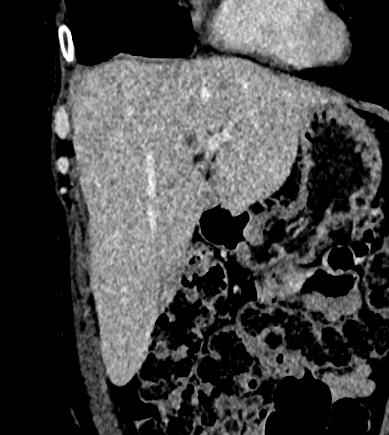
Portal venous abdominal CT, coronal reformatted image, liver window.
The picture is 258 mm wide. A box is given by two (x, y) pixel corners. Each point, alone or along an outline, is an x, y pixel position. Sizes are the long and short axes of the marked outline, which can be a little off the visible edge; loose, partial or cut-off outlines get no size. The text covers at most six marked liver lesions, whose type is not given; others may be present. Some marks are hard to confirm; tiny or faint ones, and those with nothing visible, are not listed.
FINDINGS: There is a rounded poorly enhancing, hypoattenuating lesion in the liver, measuring about 11 by 10 mm. It is hypoattenuating to the liver parenchyma by about 40 HU (55 versus 95 HU). Position: (182, 133)-(198, 147).
Impression: Rounded poorly enhancing, hypoattenuating lesion, 1.1 cm, in the liver.